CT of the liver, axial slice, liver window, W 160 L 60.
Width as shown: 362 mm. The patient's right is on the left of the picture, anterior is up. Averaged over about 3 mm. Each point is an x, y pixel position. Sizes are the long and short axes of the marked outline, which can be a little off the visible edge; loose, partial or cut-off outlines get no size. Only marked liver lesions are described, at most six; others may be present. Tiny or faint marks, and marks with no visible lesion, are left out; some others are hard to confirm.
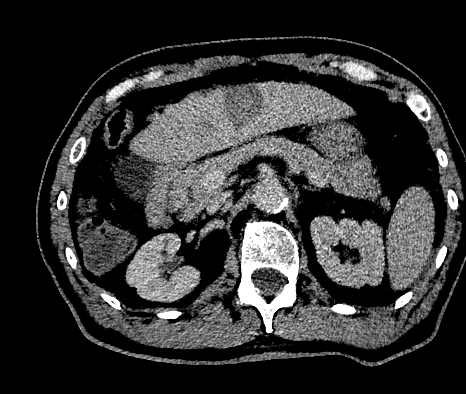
Findings: One marked liver lesion appears as two separate parts on this slice. (1a) Hypoattenuating part, mostly in the left hepatic lobe, subcapsular, at (242, 102). This slice passes near its lower end. (1b) Hypoattenuating part in the liver, at (206, 126). This slice passes near its lower end. Part 1a measures about 50 HU against about 75 HU in the liver around it.